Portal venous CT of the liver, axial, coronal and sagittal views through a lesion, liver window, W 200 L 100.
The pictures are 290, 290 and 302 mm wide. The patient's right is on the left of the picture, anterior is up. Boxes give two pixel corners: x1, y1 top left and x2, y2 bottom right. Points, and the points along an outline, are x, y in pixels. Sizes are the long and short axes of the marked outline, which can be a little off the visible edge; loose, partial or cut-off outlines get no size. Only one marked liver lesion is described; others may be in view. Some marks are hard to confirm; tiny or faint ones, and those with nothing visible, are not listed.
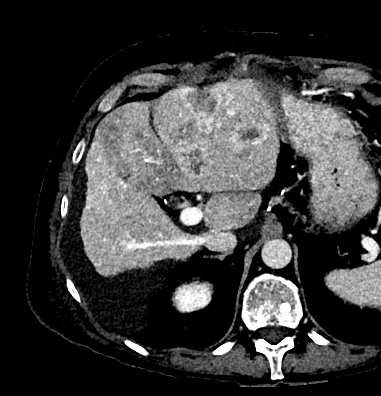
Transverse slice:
This slice shows an ovoid hypoattenuating lesion mostly in the left hepatic lobe, about 24 by 19 mm. Its attenuation is about 100 HU; the adjacent liver is about 135 HU. Its bounding box is x1=186 y1=87 x2=216 y2=112.
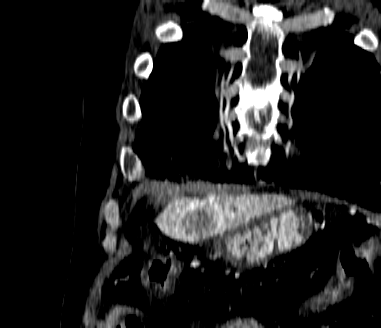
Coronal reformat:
27 by 23 mm. Location on the image: x1=182 y1=207 x2=215 y2=233.
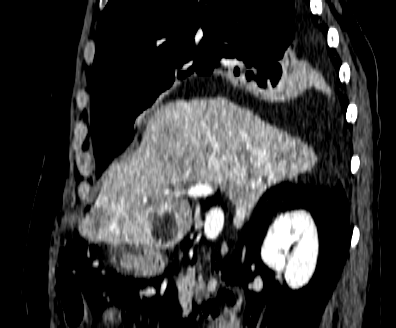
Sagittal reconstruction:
22 by 17 mm. It lies within x1=85 y1=207 x2=110 y2=233.
Conclusion: The lesion is 2.7 x 2.2 x 2.0 cm in extent (transverse x anteroposterior x craniocaudal), about 5.8 mL.